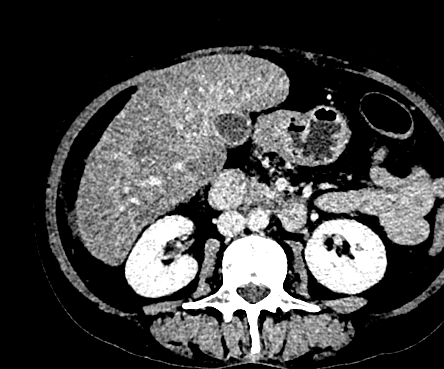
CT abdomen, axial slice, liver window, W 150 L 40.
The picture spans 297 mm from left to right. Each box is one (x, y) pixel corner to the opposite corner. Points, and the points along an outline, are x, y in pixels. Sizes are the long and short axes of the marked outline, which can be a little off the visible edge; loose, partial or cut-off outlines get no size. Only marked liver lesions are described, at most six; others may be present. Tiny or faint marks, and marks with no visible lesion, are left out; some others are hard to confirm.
- Findings: Mildly hypoattenuating lesion in the liver.
- Appearance: It measures about 40 HU against about 55 HU in the liver around it.
- Position: It lies at (206, 164).
- Impression: Mildly hypoattenuating lesion in the liver.